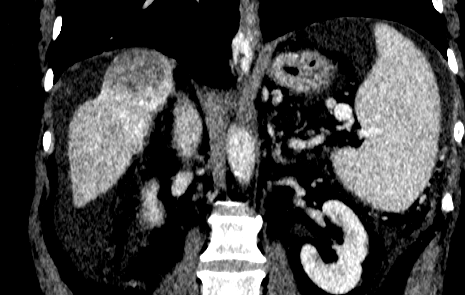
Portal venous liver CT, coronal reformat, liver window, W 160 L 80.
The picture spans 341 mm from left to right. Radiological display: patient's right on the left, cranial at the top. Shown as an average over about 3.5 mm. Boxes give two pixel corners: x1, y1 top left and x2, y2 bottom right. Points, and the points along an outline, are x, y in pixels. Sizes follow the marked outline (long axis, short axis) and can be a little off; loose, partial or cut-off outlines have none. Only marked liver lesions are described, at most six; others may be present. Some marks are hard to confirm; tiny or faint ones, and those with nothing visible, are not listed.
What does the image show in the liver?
There is a hypoattenuating mass in the right liver lobe, abutting the liver capsule, measuring about 50 x 41 mm.
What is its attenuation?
It is hypoattenuating to the liver parenchyma by about 30 HU (75 versus 105 HU). It shows heterogeneous contrast enhancement, from about 55 to 115 HU.
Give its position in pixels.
It lies within x1=104 y1=48 x2=167 y2=102.